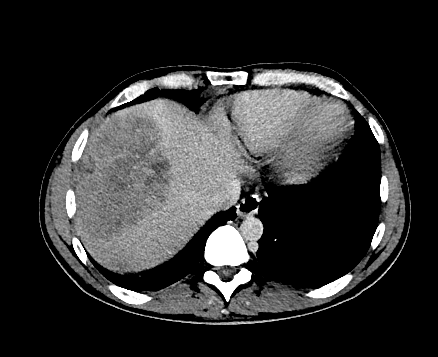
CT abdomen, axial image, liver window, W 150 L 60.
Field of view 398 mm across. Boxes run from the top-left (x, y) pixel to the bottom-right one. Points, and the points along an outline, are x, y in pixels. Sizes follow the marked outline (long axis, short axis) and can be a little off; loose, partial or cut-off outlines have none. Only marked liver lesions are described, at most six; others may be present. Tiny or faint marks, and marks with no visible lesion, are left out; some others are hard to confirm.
Findings: Ovoid hypoattenuating mass lesion mainly in the right lobe, about 124 x 80 mm. It is hypoattenuating to the liver parenchyma by about 20 HU (55 versus 75 HU). Position: (79, 112) to (170, 241).
Impression: Ovoid hypoattenuating mass lesion mainly in the right lobe, up to 12.4 cm here.